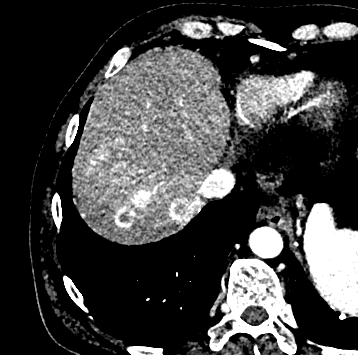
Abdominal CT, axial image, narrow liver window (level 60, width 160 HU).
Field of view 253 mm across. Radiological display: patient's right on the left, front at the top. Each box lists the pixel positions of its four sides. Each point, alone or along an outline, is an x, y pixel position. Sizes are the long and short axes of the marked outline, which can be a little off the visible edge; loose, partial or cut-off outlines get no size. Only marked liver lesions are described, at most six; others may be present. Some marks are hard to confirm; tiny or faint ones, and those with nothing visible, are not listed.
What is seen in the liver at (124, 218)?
Hypoattenuating lesion in the right liver lobe.
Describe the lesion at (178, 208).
Almost isoattenuating focal lesion in the right liver lobe. Its attenuation is about 80 HU; the adjacent liver is about 75 HU.
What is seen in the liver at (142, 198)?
Hyperattenuating lesion in the right hepatic lobe. This slice passes near its upper end.